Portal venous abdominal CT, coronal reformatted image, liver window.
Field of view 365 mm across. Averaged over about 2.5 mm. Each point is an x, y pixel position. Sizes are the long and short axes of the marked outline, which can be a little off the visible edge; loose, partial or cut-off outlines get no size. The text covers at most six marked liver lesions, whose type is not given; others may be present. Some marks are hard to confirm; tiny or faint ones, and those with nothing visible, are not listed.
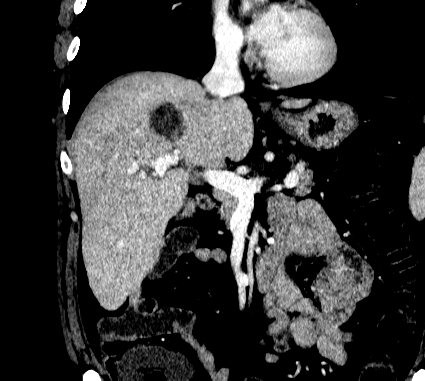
FINDINGS: There is a round poorly enhancing, hypoattenuating mass lesion in the right liver lobe, measuring about 3.4 x 2.9 cm. It is hypoattenuating to the liver parenchyma by about 70 HU (40 versus 110 HU).
IMPRESSION: Round poorly enhancing, hypoattenuating mass lesion in the right liver lobe, up to 3.4 cm here.